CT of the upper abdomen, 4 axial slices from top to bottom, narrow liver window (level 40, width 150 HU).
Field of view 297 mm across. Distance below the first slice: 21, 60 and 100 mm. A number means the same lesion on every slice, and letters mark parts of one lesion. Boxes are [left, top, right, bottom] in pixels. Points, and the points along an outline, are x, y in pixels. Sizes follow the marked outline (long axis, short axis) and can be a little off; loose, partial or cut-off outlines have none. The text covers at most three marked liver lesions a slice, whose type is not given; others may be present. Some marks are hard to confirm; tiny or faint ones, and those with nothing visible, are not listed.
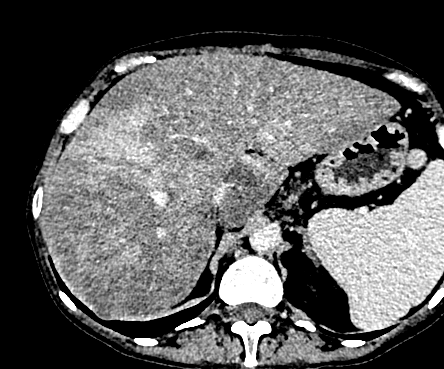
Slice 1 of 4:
This slice shows at least four marked areas, which belong to at least two liver lesions. (1a) Large mildly hypoattenuating part in the right hepatic lobe, at (146, 299). (1b) Hypoattenuating part, 41 by 25 mm overall, in the liver, within [215, 165, 262, 224]. (2a) Lobulated faintly hypoattenuating part, in the liver, at (174, 150). Part 1a measures about 35 HU against about 50 HU in the liver around it. Its outline is notched, as when neighboring lesions touch.
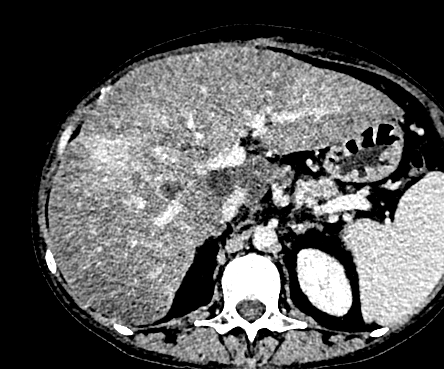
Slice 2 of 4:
There are at least six marked areas on this slice; they are parts of at least three liver lesions. (1a) Lobulated slightly hypoattenuating part in the right lobe, toward the back, at (129, 309). (1b) Part, mostly in the right hepatic lobe, at (146, 181). (1c) Hypoattenuating part, in the liver, at (219, 185). Part 1a's attenuation is about 30 HU; the adjacent liver is about 45 HU. It may consist of adjoining lesions.
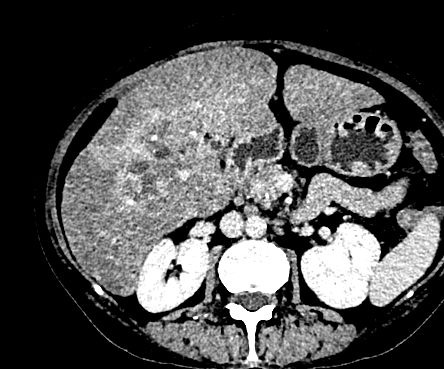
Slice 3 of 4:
This slice shows at least three marked areas that join into one lesion outside it. (1a) Large heterogeneous part, mainly in the right lobe, at (91, 186). (1b) Hypoattenuating part mainly in the right lobe, at (119, 127). (1c) Hypoattenuating part, in the liver, at (183, 150). Part 1a could be a cluster of lesions or two adjacent lesions that have merged.
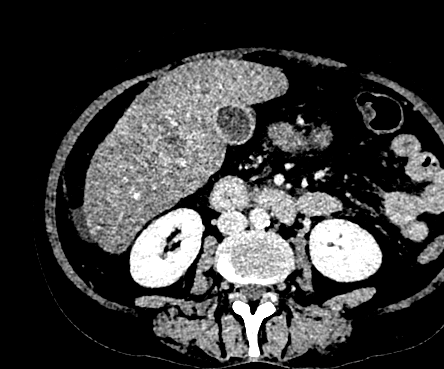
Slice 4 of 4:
One marked liver lesion appears as at least two separate parts on this slice. (1a) Part in the liver, at (148, 125). This slice passes near its lower end. (1b) Mildly hypoattenuating part, in the liver, at (147, 100). This slice passes near its lower end.
Summary: Marked liver lesions in both lobes, with areas that join one another between slices.